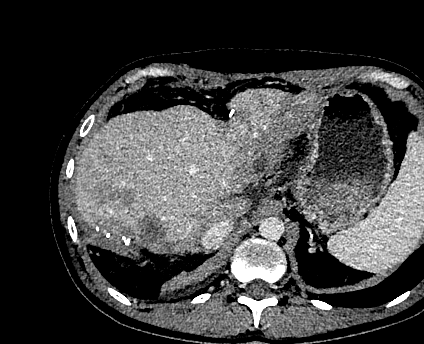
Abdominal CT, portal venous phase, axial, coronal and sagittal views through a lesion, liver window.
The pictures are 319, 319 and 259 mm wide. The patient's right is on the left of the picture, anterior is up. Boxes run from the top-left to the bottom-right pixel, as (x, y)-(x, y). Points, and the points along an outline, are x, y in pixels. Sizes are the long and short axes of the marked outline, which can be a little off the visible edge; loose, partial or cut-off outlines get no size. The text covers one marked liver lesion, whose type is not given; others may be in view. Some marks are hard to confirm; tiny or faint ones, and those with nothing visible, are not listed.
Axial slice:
A rounded hypoattenuating focal lesion is seen in the liver; it measures about 14 x 13 mm on this slice. It is hypoattenuating to the liver parenchyma by about 35 HU (35 versus 70 HU). Its bounding box is (252, 157)-(269, 174).
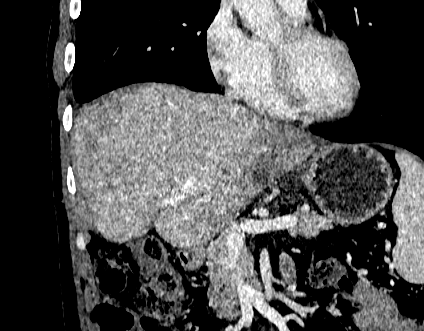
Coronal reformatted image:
It lies at (260, 177).
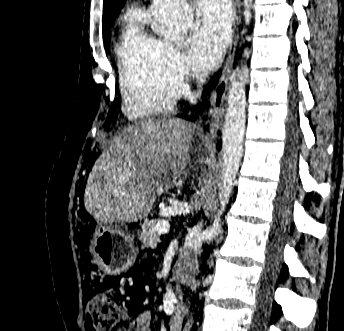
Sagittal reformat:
Position: (166, 177).
Summary: Rounded hypoattenuating focal lesion in the liver.